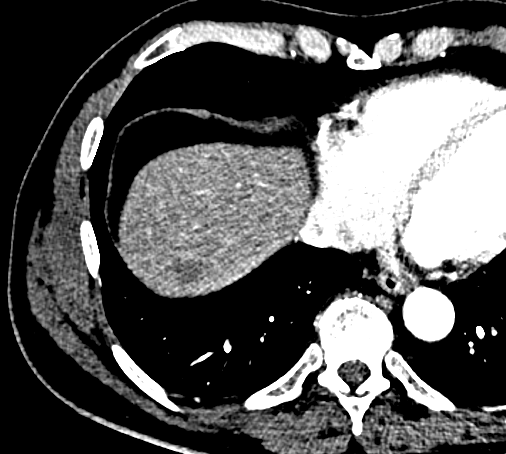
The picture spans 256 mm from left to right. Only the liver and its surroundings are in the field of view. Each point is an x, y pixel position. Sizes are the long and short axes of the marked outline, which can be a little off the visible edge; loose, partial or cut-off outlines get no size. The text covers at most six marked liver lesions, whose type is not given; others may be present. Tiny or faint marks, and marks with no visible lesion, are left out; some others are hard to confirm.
CT of the liver, axial image, liver window, W 200 L 80.
A hypoattenuating lesion is seen in the right hepatic lobe; it measures about 14 x 11 mm on this slice. Its attenuation is about 60 HU; the adjacent liver is about 95 HU. It lies at (186, 271).